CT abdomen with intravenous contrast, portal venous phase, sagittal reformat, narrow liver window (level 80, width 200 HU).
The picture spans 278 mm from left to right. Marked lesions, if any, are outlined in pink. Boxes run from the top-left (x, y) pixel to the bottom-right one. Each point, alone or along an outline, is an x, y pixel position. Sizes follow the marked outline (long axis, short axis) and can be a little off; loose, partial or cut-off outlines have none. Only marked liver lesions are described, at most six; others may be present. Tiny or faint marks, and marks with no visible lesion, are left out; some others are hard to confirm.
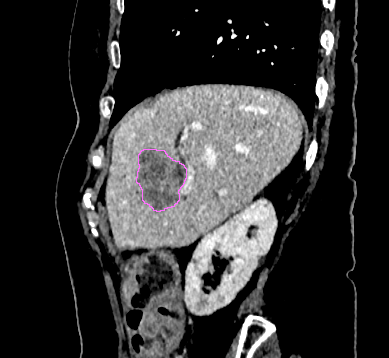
{"findings": "Hypoattenuating mass lesion in the right hepatic lobe, about 45 x 36 mm.", "appearance": "Its attenuation is about 65 HU; the adjacent liver is about 105 HU.", "impression": "Hypoattenuating mass lesion, 4.5 cm, in the right hepatic lobe."}